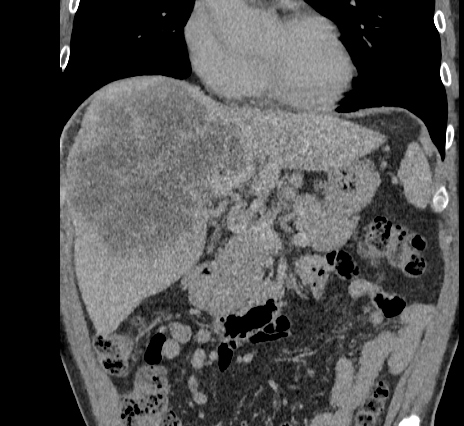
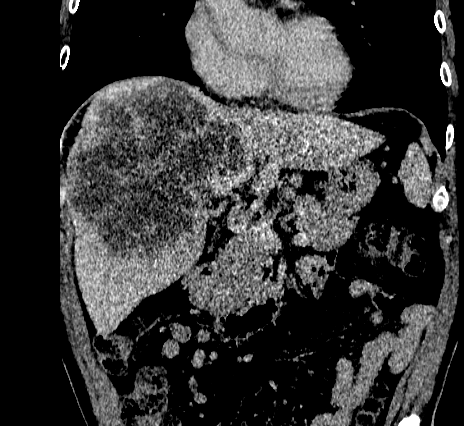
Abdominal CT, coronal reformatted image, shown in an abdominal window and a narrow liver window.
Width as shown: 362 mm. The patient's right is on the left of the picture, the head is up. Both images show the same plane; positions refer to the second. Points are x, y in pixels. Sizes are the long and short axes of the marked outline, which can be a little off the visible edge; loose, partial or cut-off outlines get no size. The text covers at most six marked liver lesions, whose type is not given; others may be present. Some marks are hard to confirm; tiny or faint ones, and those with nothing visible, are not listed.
Large hypoattenuating mass mainly in the right lobe. It is hypoattenuating to the liver parenchyma by about 40 HU (35 versus 75 HU). Its attenuation is heterogeneous, from about 10 to 70 HU. It lies at (153, 142).